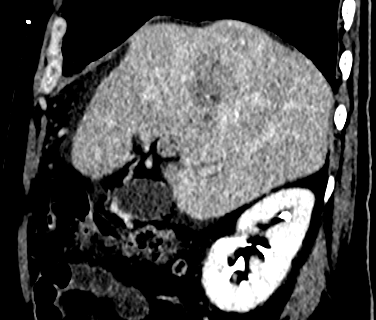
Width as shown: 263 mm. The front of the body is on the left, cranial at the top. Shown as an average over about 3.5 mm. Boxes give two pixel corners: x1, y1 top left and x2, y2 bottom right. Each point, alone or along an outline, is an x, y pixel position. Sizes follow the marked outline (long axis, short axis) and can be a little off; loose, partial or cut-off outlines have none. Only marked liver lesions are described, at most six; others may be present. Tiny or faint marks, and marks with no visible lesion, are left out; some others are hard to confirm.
Portal venous CT of the liver, sagittal reconstruction, liver window.
Findings: A large faintly hypoattenuating lesion is seen in the right liver lobe, subcapsular. Its attenuation is about 90 HU; the adjacent liver is about 105 HU. It could be a cluster of lesions or two adjacent lesions that have merged. Location on the image: (211, 86).
Conclusion: Large faintly hypoattenuating lesion in the right liver lobe on this plane.